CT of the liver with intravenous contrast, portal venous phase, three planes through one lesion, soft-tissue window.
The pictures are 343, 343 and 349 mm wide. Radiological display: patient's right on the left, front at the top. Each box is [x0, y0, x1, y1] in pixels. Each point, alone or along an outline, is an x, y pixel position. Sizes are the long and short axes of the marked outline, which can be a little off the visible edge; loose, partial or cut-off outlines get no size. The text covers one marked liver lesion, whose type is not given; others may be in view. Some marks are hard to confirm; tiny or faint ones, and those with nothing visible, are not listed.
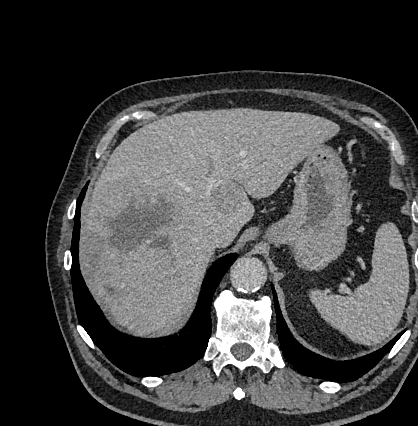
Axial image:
This slice shows a round hypoattenuating focal lesion in the left lobe, about 2.7 x 2.6 cm. It is hypoattenuating to the liver parenchyma by about 20 HU (70 versus 90 HU). Position: [211, 184, 243, 214].
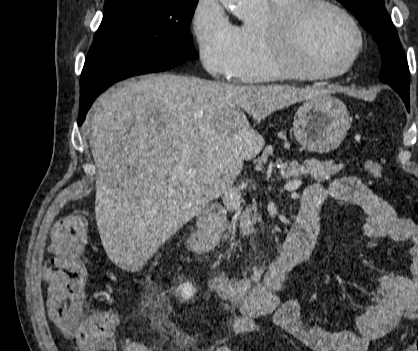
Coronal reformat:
2.7 x 2.6 cm. Its bounding box is [211, 106, 243, 137].
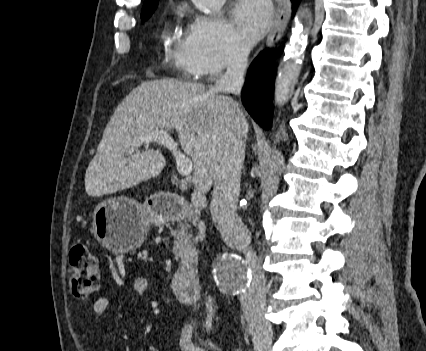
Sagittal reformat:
2.7 x 2.4 cm. Location on the image: [183, 106, 214, 137].
Summary: The lesion has a longest axial diameter of 28 mm over all slices, spans 26 mm from top to bottom and holds about 8.9 mL.